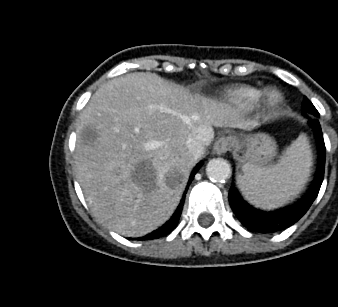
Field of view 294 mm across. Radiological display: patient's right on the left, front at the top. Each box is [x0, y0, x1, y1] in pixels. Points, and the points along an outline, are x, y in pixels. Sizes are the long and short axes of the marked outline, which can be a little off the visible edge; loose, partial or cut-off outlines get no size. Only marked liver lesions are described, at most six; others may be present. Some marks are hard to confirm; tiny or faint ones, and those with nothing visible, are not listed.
CT abdomen, portal venous phase, axial slice, abdominal window (level 60, width 360 HU).
{"findings": "There are at least three marked areas on this slice; they are parts of at least two liver lesions. (1a) Poorly enhancing, hypoattenuating part, 30 by 25 mm, in the right lobe, outline 142,160 149,160 157,171 159,180 158,187 151,193 143,193 130,179 131,169 136,163. (1b) 21 by 18 mm hypoattenuating, poorly enhancing part in the liver, outline 174,167 179,168 184,173 184,180 180,186 175,188 170,188 163,183 162,179 164,174 168,170. (2) 20 by 19 mm hypoattenuating, poorly enhancing focal lesion in the right hepatic lobe, outline 86,125 91,125 98,131 99,135 97,141 92,146 83,145 78,140 78,134 80,130.", "appearance": "Part 1a is hypoattenuating to the liver parenchyma by about 50 HU (40 versus 90 HU).", "impression": "Multiple liver lesions, up to 3.0 cm here. All are hypoattenuating to the liver."}